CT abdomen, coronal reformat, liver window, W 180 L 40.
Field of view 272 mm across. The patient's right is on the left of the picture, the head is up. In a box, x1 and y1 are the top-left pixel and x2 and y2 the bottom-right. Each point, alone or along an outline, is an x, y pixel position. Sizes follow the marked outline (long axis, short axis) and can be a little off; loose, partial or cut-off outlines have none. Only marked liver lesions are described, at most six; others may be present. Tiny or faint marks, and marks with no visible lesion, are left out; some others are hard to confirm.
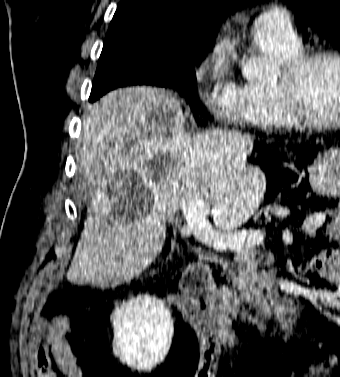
This plane shows four marked areas that join into one lesion outside it. (1a) Large lobulated hypoattenuating part in the right hepatic lobe, at (131, 200). (1b) Hypoattenuating part, mainly in the right lobe, at (159, 124). (1c) 27 x 23 mm hypoattenuating part mainly in the right lobe, outline 156,152 170,152 170,154 173,155 176,160 176,166 174,171 172,172 172,174 167,176 166,179 164,179 163,181 152,181 151,179 149,179 144,166 145,160 149,160 150,157 156,154. (1d) Hypoattenuating part, in the right liver lobe, at (111, 145). Part 1a's attenuation is about 30 HU; the adjacent liver is about 65 HU. It is heterogeneous, ranging from about 0 to 65 HU. Its outline is notched, as when neighboring lesions touch.